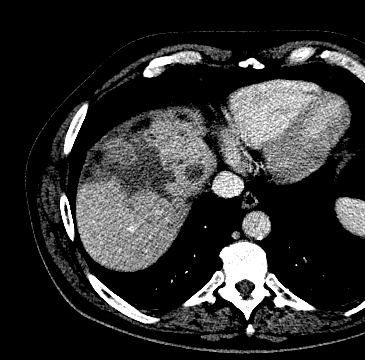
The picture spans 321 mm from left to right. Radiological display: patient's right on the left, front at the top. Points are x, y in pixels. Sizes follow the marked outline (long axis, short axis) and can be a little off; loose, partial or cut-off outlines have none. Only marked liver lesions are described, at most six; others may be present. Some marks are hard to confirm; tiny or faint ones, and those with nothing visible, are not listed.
Portal venous liver CT, transverse slice, liver window, W 160 L 80.
Description: This slice shows at least three marked liver lesions. (1) Large poorly enhancing, hypoattenuating lesion mainly in the right lobe, at (134, 164). (2) Hypoattenuating, poorly enhancing lesion, 18 x 15 mm, in the liver, at (193, 172). (3) Hypoattenuating lesion, in the liver, at (180, 162). Lesion 1's attenuation is about 50 HU; the adjacent liver is about 90 HU. It may consist of adjoining lesions.
Summary: Multiple liver lesions. All are hypoattenuating to the liver.